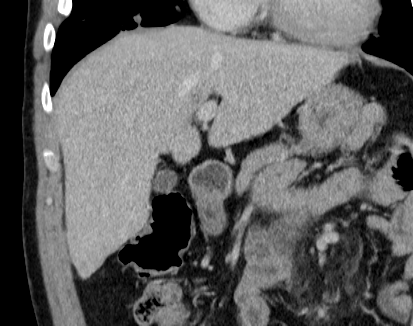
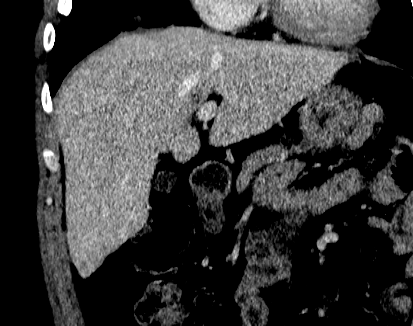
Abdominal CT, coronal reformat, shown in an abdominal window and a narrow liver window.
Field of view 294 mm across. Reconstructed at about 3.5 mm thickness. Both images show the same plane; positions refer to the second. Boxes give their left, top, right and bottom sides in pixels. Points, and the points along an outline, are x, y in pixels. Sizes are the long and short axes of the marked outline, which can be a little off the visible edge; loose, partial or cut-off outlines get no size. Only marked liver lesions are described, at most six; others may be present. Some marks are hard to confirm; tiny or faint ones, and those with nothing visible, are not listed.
On this image: Hypoattenuating focal lesion in the liver, about 9 mm. At this size it is too small to characterize. Its edge follows (197, 91) (201, 94) (200, 100) (199, 102) (193, 102) (190, 96).
Summary: Hypoattenuating focal lesion, 9 mm, in the liver.